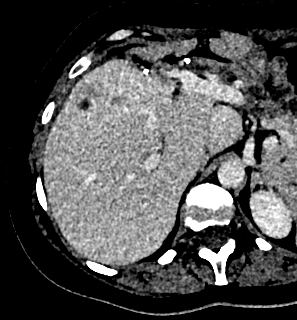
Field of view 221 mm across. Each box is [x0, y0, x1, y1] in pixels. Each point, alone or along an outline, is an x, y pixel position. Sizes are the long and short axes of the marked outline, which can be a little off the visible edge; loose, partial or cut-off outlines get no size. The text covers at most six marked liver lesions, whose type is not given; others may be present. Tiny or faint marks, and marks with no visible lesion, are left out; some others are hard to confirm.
Portal venous liver CT, transverse slice, liver window.
Findings: A hypoattenuating focal lesion is seen in the right lobe, toward the front. It is larger on the slices above. Position: (85, 104).
Summary: Hypoattenuating focal lesion in the right lobe.